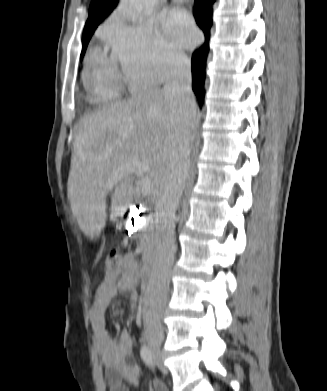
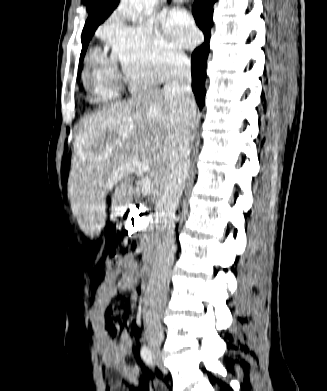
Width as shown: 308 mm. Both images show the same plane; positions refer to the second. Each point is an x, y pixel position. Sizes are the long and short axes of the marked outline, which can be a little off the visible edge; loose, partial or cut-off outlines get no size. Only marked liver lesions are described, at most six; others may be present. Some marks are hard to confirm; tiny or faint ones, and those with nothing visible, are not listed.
CT of the upper abdomen, portal venous phase, sagittal reconstruction, shown in an abdominal window and a narrow liver window.
{"findings": "This plane shows a hypoattenuating mass lesion in the left liver lobe.", "appearance": "It is hypoattenuating to the liver parenchyma by about 20 HU (80 versus 100 HU).", "position": "(96, 145).", "impression": "Hypoattenuating mass lesion in the left liver lobe."}